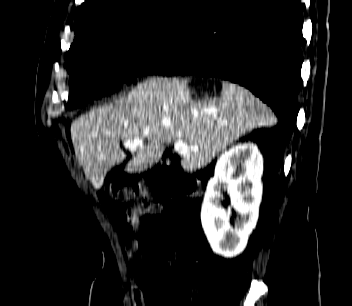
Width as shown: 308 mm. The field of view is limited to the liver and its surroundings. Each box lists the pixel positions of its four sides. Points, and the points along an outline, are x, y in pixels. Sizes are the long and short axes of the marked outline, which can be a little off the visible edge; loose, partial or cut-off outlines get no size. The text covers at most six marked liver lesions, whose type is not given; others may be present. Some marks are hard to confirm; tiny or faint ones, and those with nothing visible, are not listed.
CT of the liver with intravenous contrast, portal venous phase, sagittal reformat, narrow liver window (level 100, width 150 HU).
- Findings: There is a rounded hypoattenuating lesion in the right lobe, measuring about 31 x 27 mm.
- Appearance: It is hypoattenuating to the liver parenchyma by about 95 HU (30 versus 125 HU).
- Position: Its edge follows (193, 74) (209, 74) (210, 77) (218, 77) (218, 79) (221, 80) (222, 83) (222, 88) (219, 96) (214, 96) (213, 99) (204, 99) (203, 102) (199, 102) (198, 99) (192, 99) (188, 88) (188, 80) (189, 77) (193, 76).
- Impression: Rounded hypoattenuating lesion in the right lobe, up to 3.1 cm here.